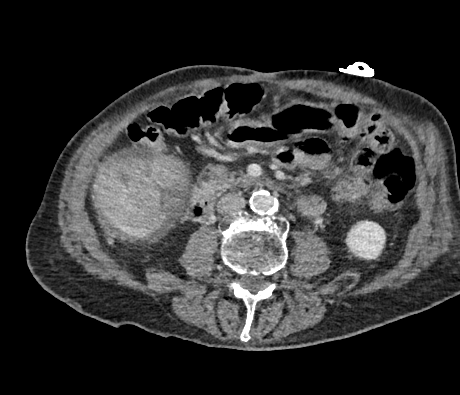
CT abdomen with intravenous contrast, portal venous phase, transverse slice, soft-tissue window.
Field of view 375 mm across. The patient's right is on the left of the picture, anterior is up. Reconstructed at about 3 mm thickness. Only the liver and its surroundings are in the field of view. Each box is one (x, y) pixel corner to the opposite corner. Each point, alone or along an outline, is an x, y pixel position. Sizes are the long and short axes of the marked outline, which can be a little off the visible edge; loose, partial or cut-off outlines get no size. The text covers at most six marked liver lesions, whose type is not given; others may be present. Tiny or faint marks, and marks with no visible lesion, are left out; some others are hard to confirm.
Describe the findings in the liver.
Large mass lesion in the right liver lobe.
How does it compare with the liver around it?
It enhances only in part, measuring from about 25 to 105 HU.
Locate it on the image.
Position: (150, 194).